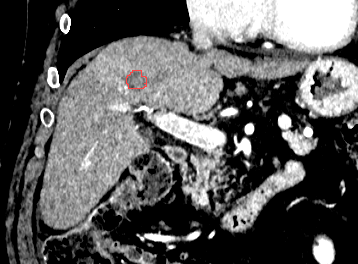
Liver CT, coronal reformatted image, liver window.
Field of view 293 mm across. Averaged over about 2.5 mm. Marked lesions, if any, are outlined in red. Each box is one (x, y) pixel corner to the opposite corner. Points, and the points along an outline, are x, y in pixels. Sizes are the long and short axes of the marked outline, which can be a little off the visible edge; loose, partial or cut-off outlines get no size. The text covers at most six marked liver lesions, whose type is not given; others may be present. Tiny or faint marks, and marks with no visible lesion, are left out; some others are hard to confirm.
Findings: Mildly hypoattenuating focal lesion in the right lobe, about 1.6 x 1.5 cm. It measures about 50 HU against about 65 HU in the liver around it.
Impression: Mildly hypoattenuating focal lesion in the right lobe, 1.6 cm on this plane.